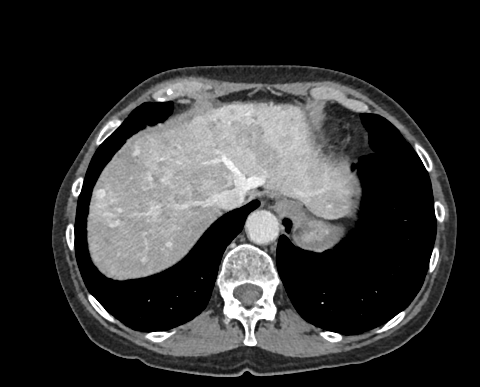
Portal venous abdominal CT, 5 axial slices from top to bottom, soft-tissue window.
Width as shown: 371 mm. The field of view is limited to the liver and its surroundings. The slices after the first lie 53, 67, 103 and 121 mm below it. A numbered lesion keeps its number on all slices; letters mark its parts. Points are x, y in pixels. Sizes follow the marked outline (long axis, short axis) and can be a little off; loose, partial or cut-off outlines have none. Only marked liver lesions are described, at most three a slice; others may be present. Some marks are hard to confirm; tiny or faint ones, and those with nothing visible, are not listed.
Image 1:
This slice shows at least two marked liver lesions. (1) 47 x 21 mm hypoattenuating mass in the left liver lobe, at (251, 136). (2) Faintly hypoattenuating lesion in the left lobe, at (317, 173). Lesion 1's attenuation is about 105 HU; the adjacent liver is about 135 HU.
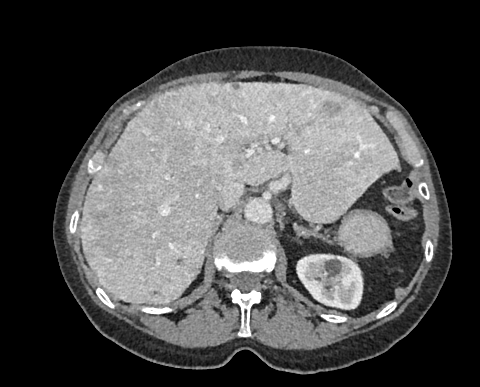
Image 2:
At least seven marked liver lesions are seen on this slice. (3) Lobulated mildly hypoattenuating mass lesion in the right liver lobe, at (104, 239). (4) Mildly hypoattenuating lesion, in the left hepatic lobe, at (348, 159). This slice passes near its lower end. (5) Rounded hypoattenuating lesion, 15 x 13 mm, in the left liver lobe, at (330, 109). Lesion 3 is hypoattenuating to the liver parenchyma by about 15 HU (100 versus 115 HU). Its outline is notched, as when neighboring lesions touch.
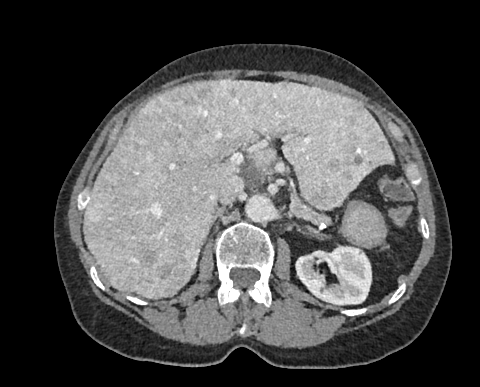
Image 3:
There are five marked areas on this slice; they are parts of four liver lesions. (6) Hypoattenuating lesion, in the right hepatic lobe, toward the back, at (175, 269). (4a) Hypoattenuating part, in the left hepatic lobe, at (351, 147). (3) Slightly hypoattenuating focal lesion, in the right liver lobe, at (108, 233). Lesion 6's attenuation is about 100 HU; the adjacent liver is about 120 HU. It could be a cluster of lesions or two adjacent lesions that have merged.
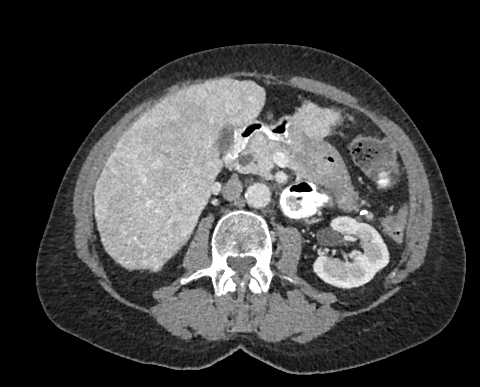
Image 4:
This slice shows at least two marked liver lesions. (7) Faintly hypoattenuating lesion, in the liver, at (172, 138). (6) Slightly hypoattenuating lesion, in the right hepatic lobe, toward the back, at (133, 253). This slice passes near its lower end. Lesion 7 measures about 115 HU against about 125 HU in the liver around it.
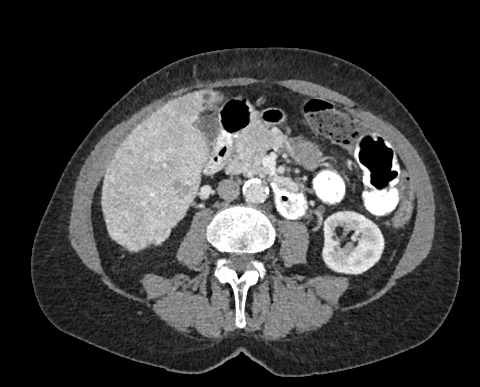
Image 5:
At least two marked liver lesions are seen on this slice. (8) 14 x 9 mm ovoid hypoattenuating lesion in the right liver lobe, at (177, 185). (9) Hypoattenuating lesion, 5 mm, in the left liver lobe, at (206, 96). At this size, lesion 9 is too small to characterize. Lesion 8's attenuation is about 90 HU; the adjacent liver is about 130 HU.
Impression: More than 15 liver lesions are marked in the scan in both lobes.